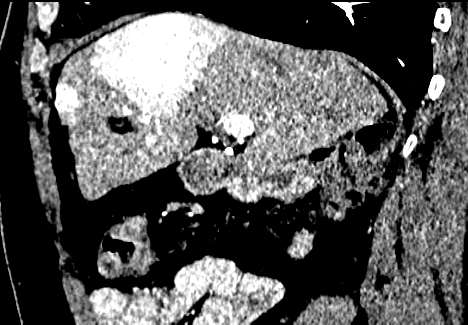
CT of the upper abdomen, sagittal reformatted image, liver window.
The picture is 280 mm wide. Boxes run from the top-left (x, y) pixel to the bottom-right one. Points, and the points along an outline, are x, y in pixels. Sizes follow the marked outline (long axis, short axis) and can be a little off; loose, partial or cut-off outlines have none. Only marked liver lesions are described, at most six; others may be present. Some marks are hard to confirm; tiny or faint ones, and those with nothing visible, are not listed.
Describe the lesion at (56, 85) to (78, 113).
Ovoid hyperattenuating focal lesion in the left liver lobe, subcapsular, about 19 by 14 mm.
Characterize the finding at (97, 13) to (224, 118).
Hyperattenuating mass lesion in the liver, subcapsular, about 78 by 63 mm. It is heterogeneous.